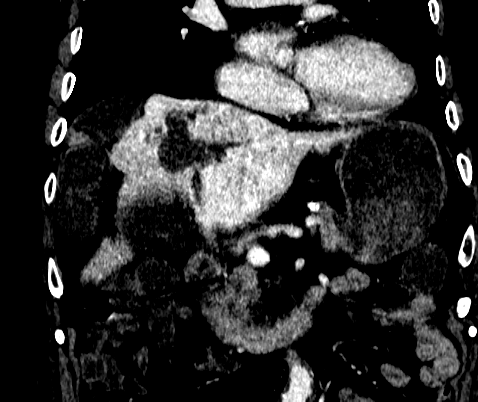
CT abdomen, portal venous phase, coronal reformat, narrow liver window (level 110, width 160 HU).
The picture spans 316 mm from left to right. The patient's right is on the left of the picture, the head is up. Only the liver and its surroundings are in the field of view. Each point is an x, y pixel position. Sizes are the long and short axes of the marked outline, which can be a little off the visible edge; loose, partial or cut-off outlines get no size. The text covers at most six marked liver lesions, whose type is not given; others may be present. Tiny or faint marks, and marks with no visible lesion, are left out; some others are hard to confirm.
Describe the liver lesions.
There is a large lobulated heterogeneously enhancing lesion in the liver.
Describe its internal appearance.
It is partially enhancing, ranging from about 30 to 180 HU. Its outline is notched, as when neighboring lesions touch.
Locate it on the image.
Location on the image: (219, 153).